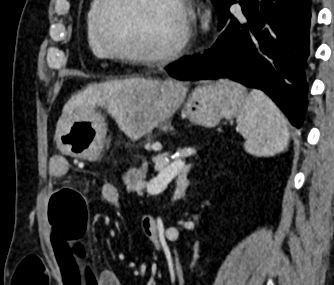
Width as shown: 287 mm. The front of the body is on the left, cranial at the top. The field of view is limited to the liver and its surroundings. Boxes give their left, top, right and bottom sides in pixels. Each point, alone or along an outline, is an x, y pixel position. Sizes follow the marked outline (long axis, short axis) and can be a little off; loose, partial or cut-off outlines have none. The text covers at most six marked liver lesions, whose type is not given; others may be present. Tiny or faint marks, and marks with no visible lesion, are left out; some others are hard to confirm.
CT abdomen, sagittal reformat, abdominal window (level 60, width 360 HU).
This plane shows a mass lesion in the left lobe, subcapsular, about 5.4 x 4.6 cm. Its outline runs through (134, 80) (160, 81) (161, 83) (168, 85) (170, 88) (171, 98) (174, 102) (173, 110) (166, 118) (158, 122) (147, 132) (140, 135) (130, 134) (121, 125) (120, 112) (116, 100) (116, 93) (119, 88) (124, 85) (130, 84).